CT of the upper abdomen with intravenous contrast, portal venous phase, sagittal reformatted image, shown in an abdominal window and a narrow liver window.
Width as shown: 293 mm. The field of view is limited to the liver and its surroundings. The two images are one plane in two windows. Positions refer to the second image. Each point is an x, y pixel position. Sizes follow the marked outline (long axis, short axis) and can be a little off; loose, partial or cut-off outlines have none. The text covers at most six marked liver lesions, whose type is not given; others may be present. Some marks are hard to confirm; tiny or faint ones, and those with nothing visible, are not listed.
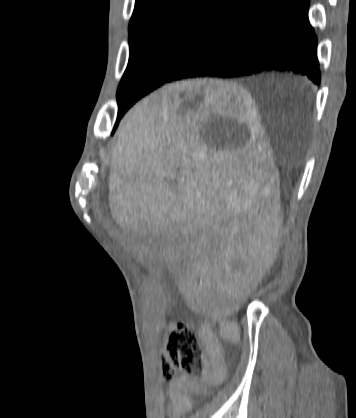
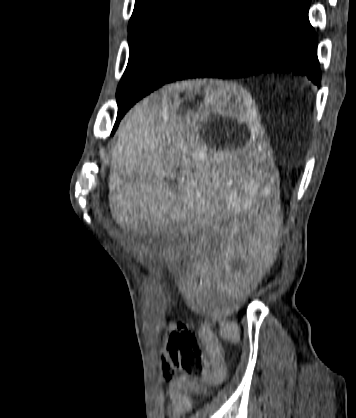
At least three marked liver lesions are seen on this plane. (1) Large slightly hypoattenuating mass in the right lobe, at (213, 118). (2) Hypoattenuating focal lesion in the right lobe, at (238, 264). (3) Hypoattenuating lesion in the right hepatic lobe, at (169, 182). Lesion 1 is hypoattenuating to the liver parenchyma by about 15 HU (65 versus 80 HU). It enhances only in part, measuring from about 20 to 95 HU.